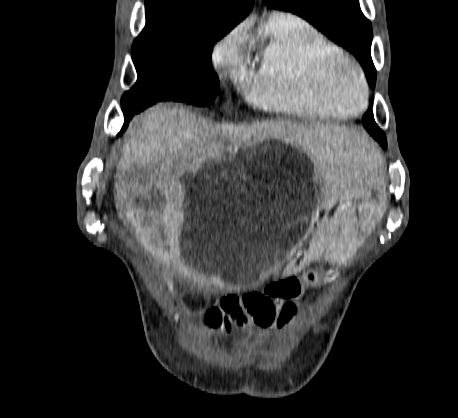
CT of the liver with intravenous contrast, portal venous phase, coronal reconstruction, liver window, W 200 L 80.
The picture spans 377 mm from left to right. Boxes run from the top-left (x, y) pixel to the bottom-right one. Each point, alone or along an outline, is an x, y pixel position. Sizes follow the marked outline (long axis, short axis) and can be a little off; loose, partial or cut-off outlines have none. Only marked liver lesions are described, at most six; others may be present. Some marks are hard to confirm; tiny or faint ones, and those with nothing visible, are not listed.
Description: There are three marked areas on this plane; they are parts of two liver lesions. (1a) Large hypoattenuating part mostly in the left hepatic lobe, at (243, 212). (1b) Hypoattenuating part, in the liver, at (150, 204). (2) Mildly hypoattenuating lesion, in the right hepatic lobe, at (139, 175). Part 1a's attenuation is about 30 HU; the adjacent liver is about 85 HU.
Summary: Multiple liver lesions in both lobes. All are hypoattenuating to the liver.